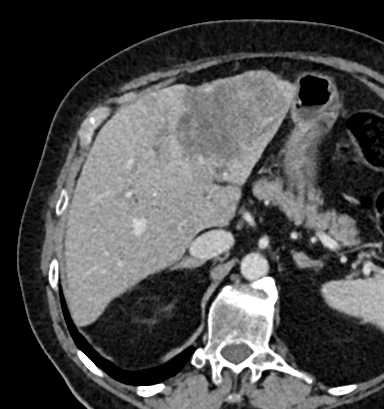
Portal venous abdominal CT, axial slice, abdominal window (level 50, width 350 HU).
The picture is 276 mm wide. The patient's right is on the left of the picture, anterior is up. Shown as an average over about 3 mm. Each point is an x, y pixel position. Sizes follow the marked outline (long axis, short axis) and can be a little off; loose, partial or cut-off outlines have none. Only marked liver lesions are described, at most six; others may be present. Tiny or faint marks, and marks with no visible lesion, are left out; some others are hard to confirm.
One marked liver lesion appears as two separate parts on this slice. (1a) 87 x 62 mm poorly enhancing, hypoattenuating part in the left lobe, subcapsular, at (218, 121). (1b) Hypoattenuating part, in the liver, at (163, 132). Part 1a's attenuation is about 60 HU; the adjacent liver is about 95 HU.